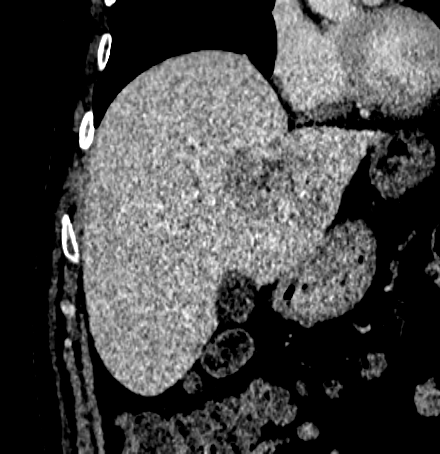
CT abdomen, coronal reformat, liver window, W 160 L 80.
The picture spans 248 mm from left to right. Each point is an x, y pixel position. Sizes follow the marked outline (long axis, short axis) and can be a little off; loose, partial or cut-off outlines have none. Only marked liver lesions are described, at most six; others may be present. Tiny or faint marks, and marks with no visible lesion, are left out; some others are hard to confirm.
On this image: Large lobulated hypoattenuating lesion mostly in the left hepatic lobe. Its attenuation is about 75 HU; the adjacent liver is about 95 HU. It is heterogeneous, ranging from about 40 to 110 HU. It could be a cluster of lesions or two adjacent lesions that have merged. It lies at (280, 186).
Conclusion: Large lobulated hypoattenuating lesion mostly in the left hepatic lobe on this plane.